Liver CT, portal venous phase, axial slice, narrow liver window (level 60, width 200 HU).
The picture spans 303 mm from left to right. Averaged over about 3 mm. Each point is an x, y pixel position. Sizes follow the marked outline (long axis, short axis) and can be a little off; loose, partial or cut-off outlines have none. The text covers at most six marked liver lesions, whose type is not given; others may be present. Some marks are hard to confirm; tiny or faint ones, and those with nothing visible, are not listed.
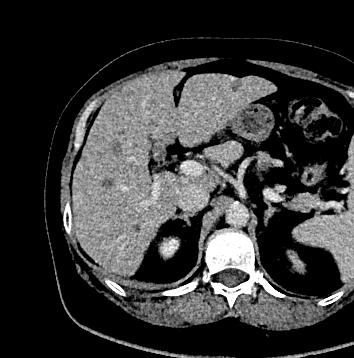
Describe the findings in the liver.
Four marked liver lesions are seen on this slice. (1) 10 x 10 mm round hypoattenuating focal lesion in the right liver lobe, at (116, 148). (2) 11 x 9 mm round hypoattenuating focal lesion in the right hepatic lobe, at (107, 182). (3) 9 x 7 mm hypoattenuating focal lesion in the left liver lobe, at (235, 86). (4) Hypoattenuating lesion in the right hepatic lobe, toward the back, at (137, 228). This slice passes near its upper end. At this size, lesion 3 is too small to characterize.
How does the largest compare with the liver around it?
Lesion 1 measures about 50 HU against about 75 HU in the liver around it.